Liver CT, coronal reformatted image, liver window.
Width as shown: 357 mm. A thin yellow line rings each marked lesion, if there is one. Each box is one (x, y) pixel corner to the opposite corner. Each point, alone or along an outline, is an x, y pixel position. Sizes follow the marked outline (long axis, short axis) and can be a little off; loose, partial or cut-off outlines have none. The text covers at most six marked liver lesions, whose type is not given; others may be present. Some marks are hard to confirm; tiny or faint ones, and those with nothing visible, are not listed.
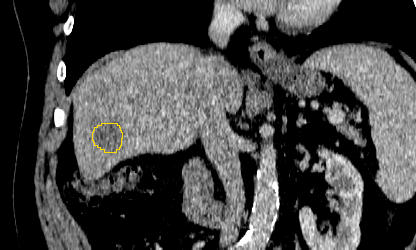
{"findings": "This plane shows a hypoattenuating focal lesion in the right liver lobe, about 2.6 x 2.4 cm.", "appearance": "It is hypoattenuating to the liver parenchyma by about 25 HU (45 versus 70 HU).", "impression": "Hypoattenuating focal lesion in the right liver lobe, up to 2.6 cm here."}